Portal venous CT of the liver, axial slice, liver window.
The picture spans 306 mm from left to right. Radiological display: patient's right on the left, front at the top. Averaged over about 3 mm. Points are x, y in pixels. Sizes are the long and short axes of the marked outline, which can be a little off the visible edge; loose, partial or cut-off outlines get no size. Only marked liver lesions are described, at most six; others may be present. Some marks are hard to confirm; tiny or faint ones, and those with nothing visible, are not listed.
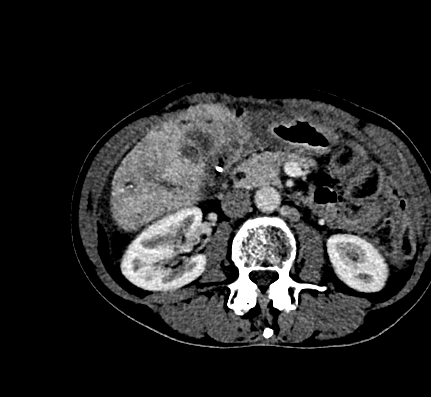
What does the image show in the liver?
This slice shows a rounded hypoattenuating, poorly enhancing lesion in the liver. This slice passes near its lower end.
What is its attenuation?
It measures about 50 HU against about 85 HU in the liver around it.
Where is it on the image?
It lies at (197, 145).